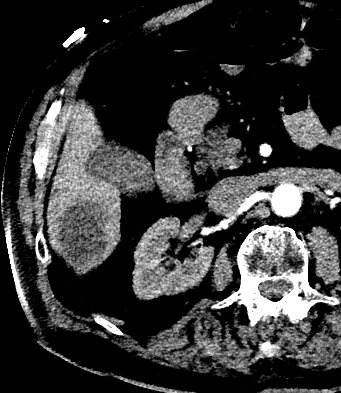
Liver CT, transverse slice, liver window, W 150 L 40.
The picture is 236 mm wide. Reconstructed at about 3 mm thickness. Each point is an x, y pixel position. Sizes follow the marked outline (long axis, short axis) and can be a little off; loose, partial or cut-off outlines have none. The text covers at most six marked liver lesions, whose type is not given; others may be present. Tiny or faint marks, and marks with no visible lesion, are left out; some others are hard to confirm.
On this image: Rounded hypoattenuating lesion in the right liver lobe, about 4.0 x 3.5 cm. It measures about 20 HU against about 50 HU in the liver around it.
Summary: Rounded hypoattenuating lesion in the right liver lobe, 4.0 cm on this slice.